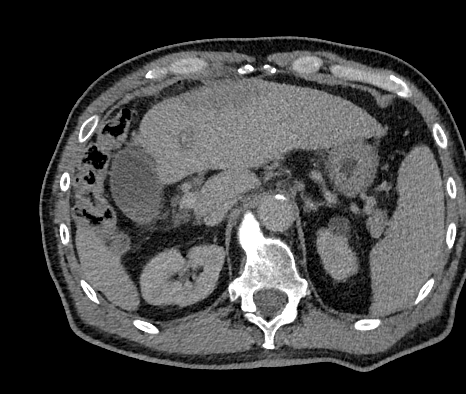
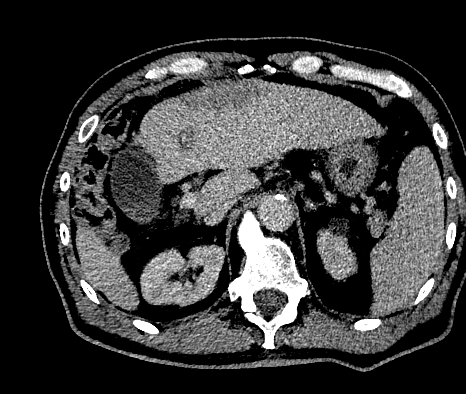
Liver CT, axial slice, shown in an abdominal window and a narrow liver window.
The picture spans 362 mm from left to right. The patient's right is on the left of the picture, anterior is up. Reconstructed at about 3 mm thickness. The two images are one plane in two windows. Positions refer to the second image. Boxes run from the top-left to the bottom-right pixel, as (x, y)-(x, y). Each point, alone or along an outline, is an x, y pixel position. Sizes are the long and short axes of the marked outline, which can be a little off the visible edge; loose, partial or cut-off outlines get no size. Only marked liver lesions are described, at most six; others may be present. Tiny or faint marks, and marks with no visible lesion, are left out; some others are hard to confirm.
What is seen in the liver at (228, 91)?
Slightly hypoattenuating mass lesion mostly in the left hepatic lobe. This slice passes near its lower end. It is hypoattenuating to the liver parenchyma by about 15 HU (55 versus 70 HU).
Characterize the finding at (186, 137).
Ovoid hypoattenuating lesion in the liver. It is larger on the slices above. It is hypoattenuating to the liver parenchyma by about 25 HU (50 versus 75 HU).